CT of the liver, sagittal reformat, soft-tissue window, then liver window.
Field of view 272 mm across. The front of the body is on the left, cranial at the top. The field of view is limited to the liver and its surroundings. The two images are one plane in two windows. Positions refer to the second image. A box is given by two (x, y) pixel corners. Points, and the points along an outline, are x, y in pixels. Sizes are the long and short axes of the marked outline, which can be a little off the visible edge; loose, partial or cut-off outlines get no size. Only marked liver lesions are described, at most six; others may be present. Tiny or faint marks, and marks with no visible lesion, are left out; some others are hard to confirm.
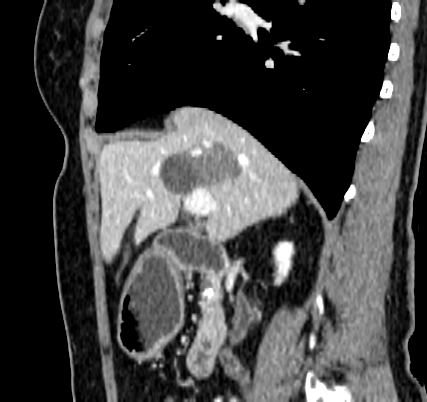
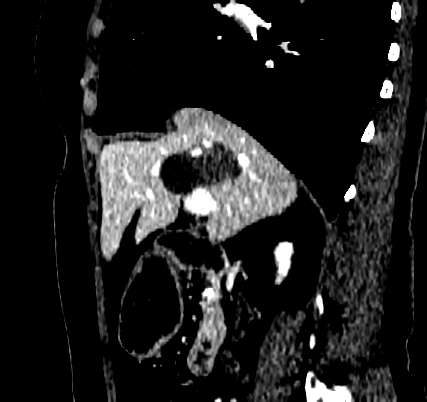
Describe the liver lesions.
A hypoattenuating lesion is seen in the liver; it measures about 51 by 26 mm on this plane.
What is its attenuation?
It measures about 45 HU against about 135 HU in the liver around it. It is heterogeneous, ranging from about 5 to 75 HU. Its margin is well defined.
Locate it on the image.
Its outline runs through (211, 144) (223, 144) (227, 151) (231, 151) (239, 166) (239, 175) (236, 178) (224, 178) (214, 187) (193, 187) (189, 194) (172, 194) (168, 191) (161, 178) (164, 160) (174, 154) (190, 154) (194, 157) (210, 148).